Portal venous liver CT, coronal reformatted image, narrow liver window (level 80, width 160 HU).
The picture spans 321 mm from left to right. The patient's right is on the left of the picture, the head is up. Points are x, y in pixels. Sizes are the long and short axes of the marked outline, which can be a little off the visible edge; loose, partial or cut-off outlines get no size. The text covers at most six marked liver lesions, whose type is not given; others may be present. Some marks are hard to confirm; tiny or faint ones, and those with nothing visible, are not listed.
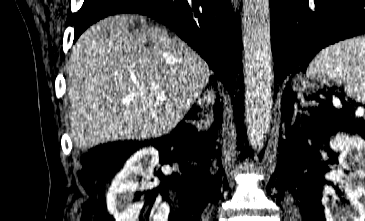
- Findings: One marked liver lesion appears as two separate parts on this plane. (1a) 16 by 13 mm rounded poorly enhancing, hypoattenuating part in the right liver lobe, at (137, 25). (1b) Hypoattenuating part, in the right lobe, at (149, 22).
- Appearance: Part 1a is hypoattenuating to the liver parenchyma by about 40 HU (45 versus 85 HU).